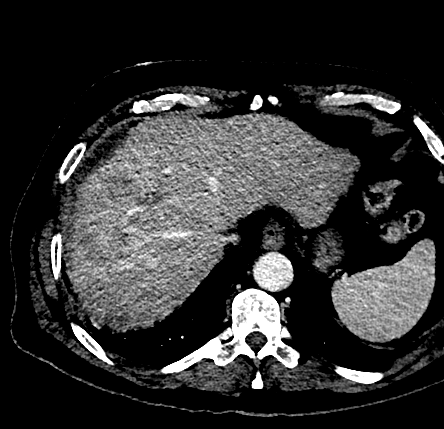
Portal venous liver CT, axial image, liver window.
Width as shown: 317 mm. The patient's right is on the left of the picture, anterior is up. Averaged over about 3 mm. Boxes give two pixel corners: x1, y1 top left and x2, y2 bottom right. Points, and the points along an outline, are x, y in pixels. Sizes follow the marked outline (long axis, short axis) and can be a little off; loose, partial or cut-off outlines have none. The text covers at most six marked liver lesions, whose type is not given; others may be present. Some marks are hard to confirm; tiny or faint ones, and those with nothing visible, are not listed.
Description: Mildly hypoattenuating lesion in the right hepatic lobe. It measures about 75 HU against about 90 HU in the liver around it. Position: (120, 188).
Impression: Mildly hypoattenuating lesion in the right hepatic lobe.